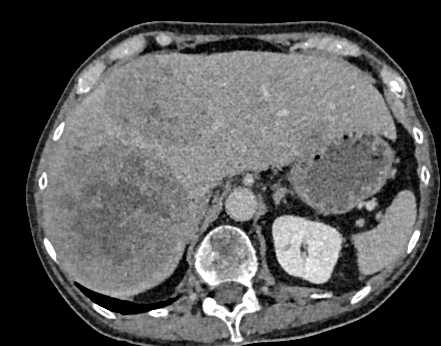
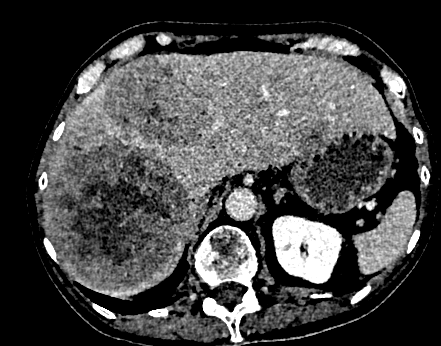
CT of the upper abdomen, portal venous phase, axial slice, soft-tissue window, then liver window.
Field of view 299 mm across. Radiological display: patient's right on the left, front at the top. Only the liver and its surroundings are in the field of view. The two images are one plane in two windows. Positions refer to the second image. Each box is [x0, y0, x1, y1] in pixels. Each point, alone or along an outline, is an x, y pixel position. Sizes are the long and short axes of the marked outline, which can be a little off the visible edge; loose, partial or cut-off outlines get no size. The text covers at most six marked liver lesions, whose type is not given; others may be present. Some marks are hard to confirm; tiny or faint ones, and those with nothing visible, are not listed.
{"findings": "There are three marked areas on this slice; they are parts of two liver lesions. (1a) 102 by 91 mm hypoattenuating part mostly in the right hepatic lobe, outline 105,140 127,144 166,166 186,190 189,200 186,217 178,231 172,255 165,265 149,278 133,285 100,286 84,278 60,242 55,223 56,183 67,160 76,148 85,151. (1b) Ovoid mildly hypoattenuating part, 75 by 52 mm, in the liver, outline 151,59 169,65 179,77 203,91 205,95 204,101 212,122 198,141 187,144 159,142 144,136 135,129 119,127 109,118 105,106 105,94 111,82 121,74. (2) Hypoattenuating lesion in the left lobe, at (312, 138). It is larger on the slices above.", "appearance": "Part 1a's attenuation is about 50 HU; the adjacent liver is about 85 HU. It enhances only in part, measuring from about 20 to 75 HU.", "impression": "Multiple liver lesions in both lobes, up to 10.2 cm here. All are hypoattenuating to the liver."}